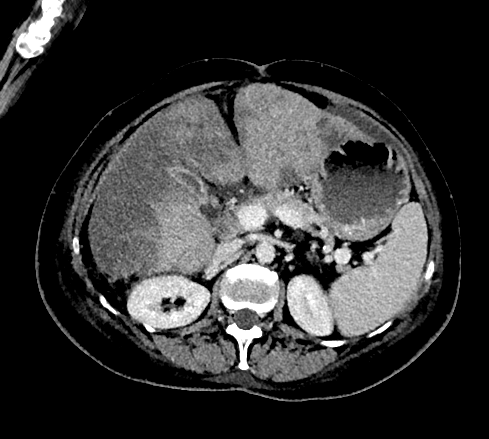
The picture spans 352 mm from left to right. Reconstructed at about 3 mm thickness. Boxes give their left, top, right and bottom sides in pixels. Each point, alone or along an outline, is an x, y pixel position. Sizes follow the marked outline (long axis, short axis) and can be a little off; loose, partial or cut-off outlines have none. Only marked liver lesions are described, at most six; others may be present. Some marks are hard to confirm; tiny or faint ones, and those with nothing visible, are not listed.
CT of the upper abdomen, transverse slice, narrow liver window (level 50, width 200 HU).
On this image: At least three marked liver lesions are seen on this slice. (1) Large lobulated hypoattenuating lesion, mostly in the right hepatic lobe, subcapsular, at (123, 234). (2) 1.7 x 1.5 cm round hypoattenuating lesion in the left lobe, within left=279, top=166, right=298, bottom=188. (3) Hypoattenuating lesion in the left lobe, at (324, 128). Lesion 1 measures about 30 HU against about 50 HU in the liver around it. It could be a cluster of lesions or two adjacent lesions that have merged.
IMPRESSION: Multiple liver lesions in both lobes. All are hypoattenuating to the liver.